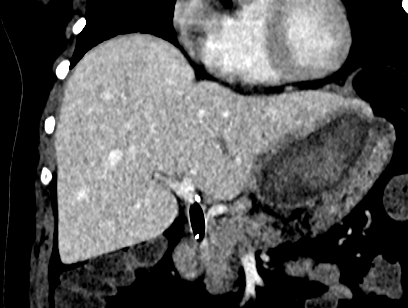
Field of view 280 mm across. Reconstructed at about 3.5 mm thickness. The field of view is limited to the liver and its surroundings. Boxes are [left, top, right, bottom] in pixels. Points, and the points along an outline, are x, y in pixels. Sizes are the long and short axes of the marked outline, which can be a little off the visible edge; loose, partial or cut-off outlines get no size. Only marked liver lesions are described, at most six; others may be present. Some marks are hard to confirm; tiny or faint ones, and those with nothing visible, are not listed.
CT of the liver with intravenous contrast, portal venous phase, coronal reformat, narrow liver window (level 90, width 160 HU).
{"findings": "Poorly enhancing, hypoattenuating mass in the left liver lobe, about 92 x 44 mm.", "appearance": "Its attenuation is about 55 HU; the adjacent liver is about 100 HU.", "position": "It lies within [256, 108, 369, 204].", "impression": "Poorly enhancing, hypoattenuating mass in the left liver lobe, 9.2 cm on this plane."}